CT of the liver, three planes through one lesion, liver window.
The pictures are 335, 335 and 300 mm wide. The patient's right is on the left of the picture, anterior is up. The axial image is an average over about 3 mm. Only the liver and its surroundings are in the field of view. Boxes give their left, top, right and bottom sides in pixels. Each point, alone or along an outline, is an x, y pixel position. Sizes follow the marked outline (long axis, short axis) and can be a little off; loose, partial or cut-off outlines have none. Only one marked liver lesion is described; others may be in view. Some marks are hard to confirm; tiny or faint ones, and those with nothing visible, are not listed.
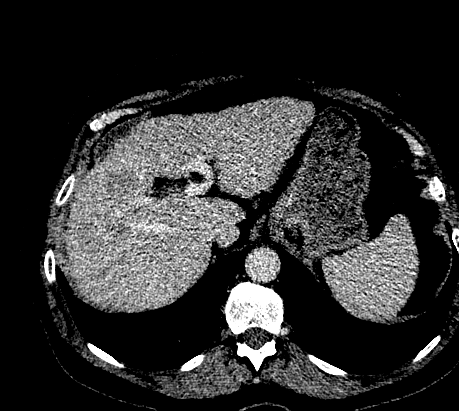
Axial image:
Hypoattenuating focal lesion in the right lobe, about 2.1 x 1.7 cm. It measures about 65 HU against about 85 HU in the liver around it. It lies within left=107, top=174, right=134, bottom=195.
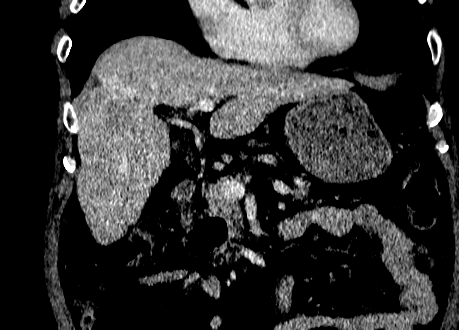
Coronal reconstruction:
2.4 x 2.0 cm. Its bounding box is left=106, top=100, right=134, bottom=129.
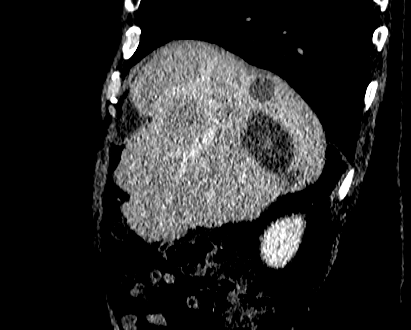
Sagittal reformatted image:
Location on the image: (185, 111).
Conclusion: Hypoattenuating focal lesion in the right lobe.